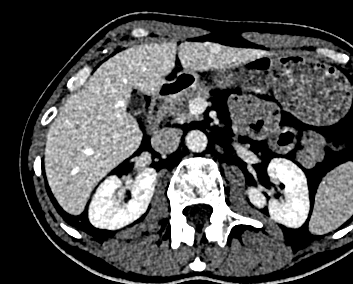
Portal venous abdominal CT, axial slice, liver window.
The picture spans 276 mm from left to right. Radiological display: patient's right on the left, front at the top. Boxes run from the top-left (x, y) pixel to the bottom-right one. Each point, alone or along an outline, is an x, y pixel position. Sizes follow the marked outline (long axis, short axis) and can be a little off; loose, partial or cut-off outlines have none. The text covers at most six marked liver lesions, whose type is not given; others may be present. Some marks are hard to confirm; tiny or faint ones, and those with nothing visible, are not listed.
{"findings": "This slice shows an oval hyperattenuating focal lesion in the left hepatic lobe, about 1.4 x 0.8 cm.", "appearance": "It measures about 135 HU against about 115 HU in the liver around it.", "position": "(205, 42) to (220, 54).", "impression": "Oval hyperattenuating focal lesion, 1.4 cm, in the left hepatic lobe."}